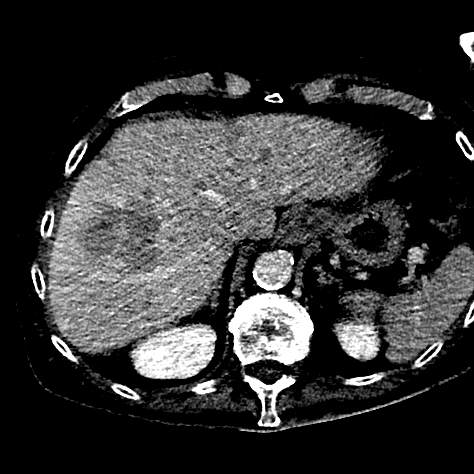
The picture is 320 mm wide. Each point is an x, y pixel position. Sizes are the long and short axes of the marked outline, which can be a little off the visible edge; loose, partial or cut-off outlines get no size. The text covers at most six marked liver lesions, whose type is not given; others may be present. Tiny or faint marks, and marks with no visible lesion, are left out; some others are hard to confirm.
Abdominal CT, portal venous phase, axial slice, liver window.
Description: Two marked liver lesions are seen on this slice. (1) Large lobulated hypoattenuating lesion, in the right hepatic lobe, at (139, 224). This slice passes near its upper end. (2) Hypoattenuating focal lesion in the left liver lobe, at (267, 152). Lesion 1 is hypoattenuating to the liver parenchyma by about 30 HU (95 versus 125 HU). Its outline is notched, as when neighboring lesions touch.
Summary: Two liver lesions in both lobes on this slice.